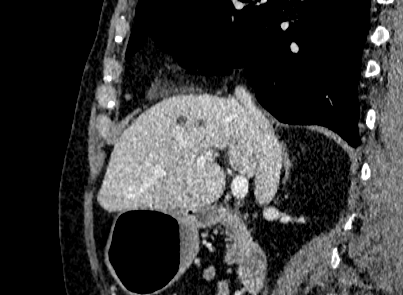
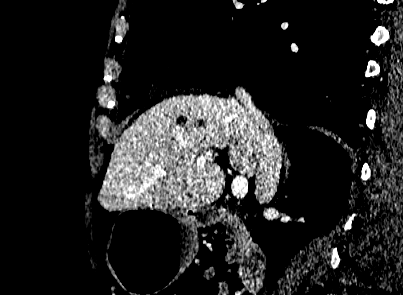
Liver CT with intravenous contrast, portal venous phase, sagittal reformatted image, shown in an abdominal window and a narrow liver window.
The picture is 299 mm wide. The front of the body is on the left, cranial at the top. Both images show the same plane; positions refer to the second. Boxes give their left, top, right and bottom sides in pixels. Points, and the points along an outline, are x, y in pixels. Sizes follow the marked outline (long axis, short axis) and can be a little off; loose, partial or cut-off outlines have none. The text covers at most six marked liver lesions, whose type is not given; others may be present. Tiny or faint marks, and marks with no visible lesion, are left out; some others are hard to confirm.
This plane shows two marked liver lesions. (1) 0.7 cm hypoattenuating focal lesion in the liver, outline (179, 116) (184, 117) (185, 122) (183, 124) (177, 123) (177, 119). (2) Hypoattenuating lesion, 0.7 cm, in the liver, outline (200, 119) (205, 121) (204, 126) (198, 126) (197, 121). At this size, both are too small to characterize.